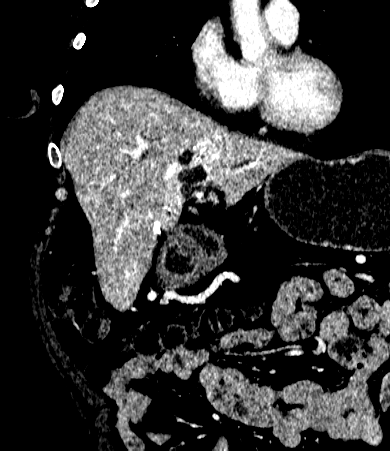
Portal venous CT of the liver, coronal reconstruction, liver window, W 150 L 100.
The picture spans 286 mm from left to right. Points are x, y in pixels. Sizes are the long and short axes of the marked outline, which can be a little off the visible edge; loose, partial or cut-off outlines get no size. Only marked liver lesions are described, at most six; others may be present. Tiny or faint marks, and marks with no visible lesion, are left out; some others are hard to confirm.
A hypoattenuating focal lesion is seen in the liver. It measures about 35 HU against about 130 HU in the liver around it. It is well defined. Location on the image: (189, 177).